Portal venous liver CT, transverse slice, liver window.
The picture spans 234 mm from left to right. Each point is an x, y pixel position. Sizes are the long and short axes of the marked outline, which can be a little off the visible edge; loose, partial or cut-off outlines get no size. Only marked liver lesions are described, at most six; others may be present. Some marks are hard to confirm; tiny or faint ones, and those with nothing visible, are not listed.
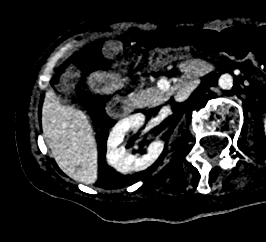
Description: This slice shows a hypoattenuating lesion in the right hepatic lobe, toward the back, about 8 by 6 mm. Position: (78, 167).
IMPRESSION: Hypoattenuating lesion in the right hepatic lobe, up to 8 mm here.